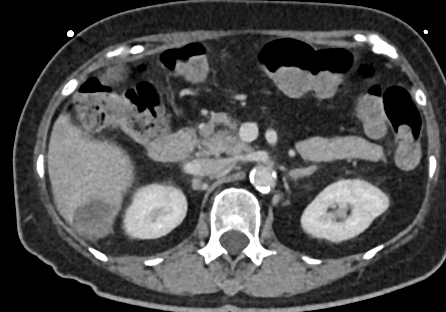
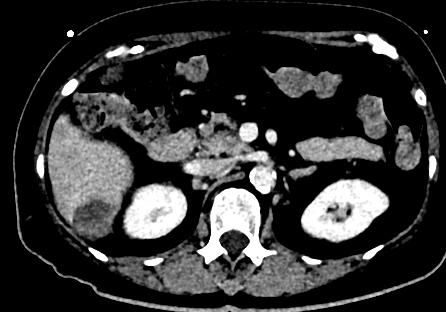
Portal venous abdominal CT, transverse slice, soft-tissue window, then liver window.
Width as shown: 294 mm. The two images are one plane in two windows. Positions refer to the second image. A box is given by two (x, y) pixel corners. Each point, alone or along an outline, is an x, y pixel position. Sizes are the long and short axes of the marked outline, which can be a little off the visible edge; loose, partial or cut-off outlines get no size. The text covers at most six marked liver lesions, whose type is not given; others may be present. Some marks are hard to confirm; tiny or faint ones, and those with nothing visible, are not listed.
Findings: This slice shows a rounded hypoattenuating, poorly enhancing focal lesion in the right liver lobe, toward the back, subcapsular, about 29 by 26 mm. Its attenuation is about 40 HU; the adjacent liver is about 95 HU. Its bounding box is (72, 197)-(113, 235).
Impression: Rounded hypoattenuating, poorly enhancing focal lesion in the right liver lobe, up to 2.9 cm here.